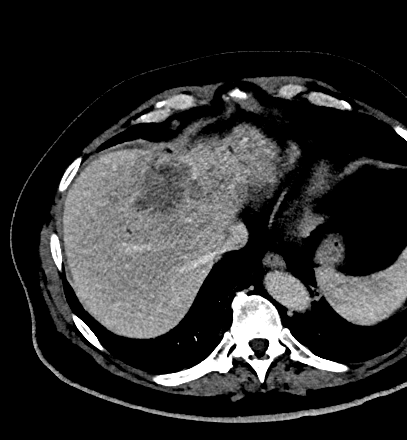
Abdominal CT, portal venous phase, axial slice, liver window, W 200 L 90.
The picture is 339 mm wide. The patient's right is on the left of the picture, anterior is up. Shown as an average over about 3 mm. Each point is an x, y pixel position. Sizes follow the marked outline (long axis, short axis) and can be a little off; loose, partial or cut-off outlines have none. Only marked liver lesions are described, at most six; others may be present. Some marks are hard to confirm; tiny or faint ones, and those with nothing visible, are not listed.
Findings: This slice shows a large hypoattenuating lesion in the liver. It is larger on the slices below. Position: (161, 188).
Impression: Large hypoattenuating lesion in the liver on this slice.